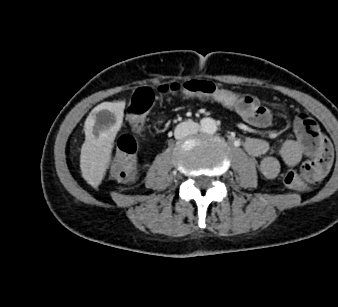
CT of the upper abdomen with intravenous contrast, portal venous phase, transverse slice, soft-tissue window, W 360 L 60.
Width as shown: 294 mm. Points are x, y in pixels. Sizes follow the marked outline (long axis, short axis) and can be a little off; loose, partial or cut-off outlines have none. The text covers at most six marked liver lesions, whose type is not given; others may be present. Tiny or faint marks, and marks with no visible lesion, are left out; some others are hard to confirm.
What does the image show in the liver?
Ovoid hypoattenuating lesion in the right liver lobe, about 24 x 17 mm.
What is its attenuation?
It measures about 20 HU against about 115 HU in the liver around it.